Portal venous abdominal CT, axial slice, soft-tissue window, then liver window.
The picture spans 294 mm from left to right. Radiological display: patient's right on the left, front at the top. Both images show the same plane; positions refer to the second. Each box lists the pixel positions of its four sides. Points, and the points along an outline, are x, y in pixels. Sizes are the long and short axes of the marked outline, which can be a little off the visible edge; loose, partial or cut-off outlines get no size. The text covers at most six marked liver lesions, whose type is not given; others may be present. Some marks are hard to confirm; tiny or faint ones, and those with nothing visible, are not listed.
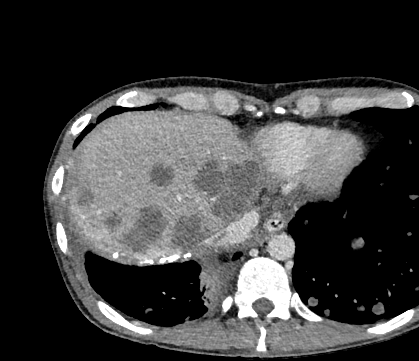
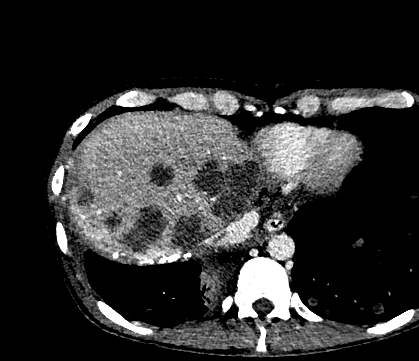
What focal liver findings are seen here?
This slice shows six marked areas, which belong to four liver lesions. (1a) Hypoattenuating, poorly enhancing part, 52 x 48 mm, in the liver, outline (205, 160) (214, 160) (223, 166) (245, 160) (253, 160) (259, 164) (261, 179) (256, 194) (249, 208) (235, 220) (223, 222) (215, 216) (212, 212) (212, 198) (199, 191) (194, 185) (195, 167) (191, 163) (193, 161) (199, 163). (1b) 37 x 23 mm hypoattenuating, poorly enhancing part in the right liver lobe, posteriorly, outline (147, 206) (156, 207) (161, 211) (167, 222) (167, 228) (161, 237) (145, 251) (133, 252) (127, 250) (120, 241) (121, 235) (134, 223) (140, 210). (2) Hypoattenuating focal lesion, 29 x 24 mm, mostly in the right hepatic lobe, outline (182, 215) (198, 215) (203, 218) (210, 228) (210, 233) (207, 237) (195, 246) (185, 250) (175, 247) (171, 240) (172, 225). (3) Round hypoattenuating focal lesion, 17 x 16 mm, in the right liver lobe, outline (157, 164) (162, 164) (172, 170) (173, 175) (169, 183) (165, 185) (158, 185) (151, 181) (151, 170). (4) Ovoid poorly enhancing, hypoattenuating focal lesion, 17 x 11 mm, in the right liver lobe, outline (79, 183) (84, 183) (91, 191) (92, 200) (89, 204) (84, 205) (78, 201) (77, 185). (1c) Round hypoattenuating part, 12 x 11 mm, in the right lobe, toward the back, outline (112, 214) (117, 215) (121, 221) (119, 226) (114, 229) (110, 229) (104, 224) (105, 219).
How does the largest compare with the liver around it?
Part 1a measures about 35 HU against about 95 HU in the liver around it.